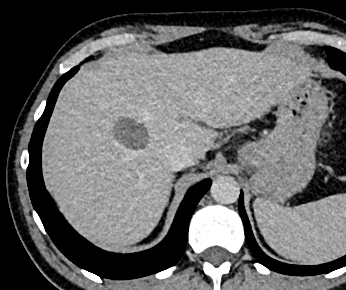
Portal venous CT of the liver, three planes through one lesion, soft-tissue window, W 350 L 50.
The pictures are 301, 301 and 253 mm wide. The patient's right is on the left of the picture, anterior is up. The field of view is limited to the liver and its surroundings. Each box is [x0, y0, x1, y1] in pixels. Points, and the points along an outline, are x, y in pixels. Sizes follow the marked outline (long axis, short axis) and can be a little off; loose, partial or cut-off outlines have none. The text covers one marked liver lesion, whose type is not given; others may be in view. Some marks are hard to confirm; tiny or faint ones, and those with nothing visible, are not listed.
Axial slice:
Oval hypoattenuating mass lesion mostly in the right hepatic lobe, about 3.3 x 2.5 cm. It is hypoattenuating to the liver parenchyma by about 70 HU (35 versus 105 HU). It is well circumscribed. It lies within [114, 118, 148, 148].
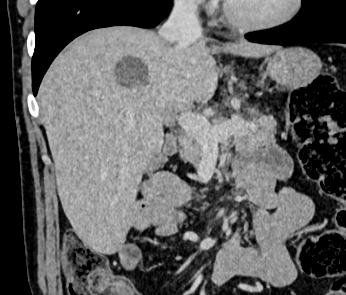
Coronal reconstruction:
3.1 x 2.9 cm. It lies within [114, 55, 147, 87].
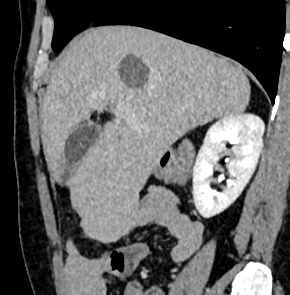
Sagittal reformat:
3.0 x 2.6 cm. It lies within [119, 54, 148, 87].
Summary: The lesion is 3.0 x 2.7 x 3.0 cm in extent (transverse x anteroposterior x craniocaudal), about 12 mL.